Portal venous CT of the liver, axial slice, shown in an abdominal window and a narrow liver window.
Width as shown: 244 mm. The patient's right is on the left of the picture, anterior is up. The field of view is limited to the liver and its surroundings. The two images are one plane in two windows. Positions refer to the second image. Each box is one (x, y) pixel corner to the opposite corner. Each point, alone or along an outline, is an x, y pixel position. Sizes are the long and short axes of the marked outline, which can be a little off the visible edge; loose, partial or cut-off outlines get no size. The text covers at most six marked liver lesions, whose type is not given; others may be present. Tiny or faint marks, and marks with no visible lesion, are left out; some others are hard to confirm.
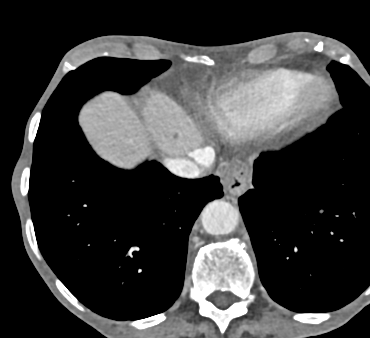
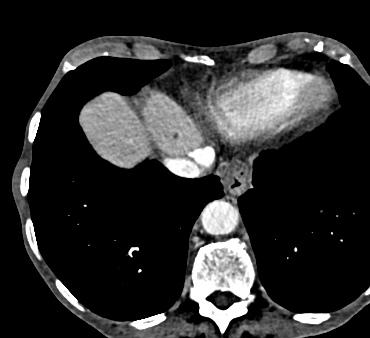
On this image: Hypoattenuating lesion in the liver, about 5 mm. At this size it is too small to characterize. Position: (172, 133) to (178, 139).
IMPRESSION: Hypoattenuating lesion in the liver, up to 5 mm here.